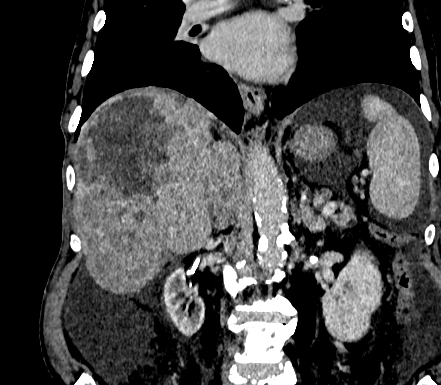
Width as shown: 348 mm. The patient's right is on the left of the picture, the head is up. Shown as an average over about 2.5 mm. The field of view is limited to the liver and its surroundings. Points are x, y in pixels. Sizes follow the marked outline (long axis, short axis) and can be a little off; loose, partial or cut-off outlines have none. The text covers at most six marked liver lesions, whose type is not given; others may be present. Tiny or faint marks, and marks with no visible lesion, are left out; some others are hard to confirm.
CT of the liver, coronal reformat, liver window, W 160 L 60.
This plane shows at least two marked liver lesions. (1) Large hypoattenuating lesion, in the right liver lobe, at (125, 149). (2) 9 by 7 mm hypoattenuating focal lesion in the right lobe, subcapsular, at (180, 99). At this size, lesion 2 is too small to characterize. Lesion 1's attenuation is about 30 HU; the adjacent liver is about 65 HU.